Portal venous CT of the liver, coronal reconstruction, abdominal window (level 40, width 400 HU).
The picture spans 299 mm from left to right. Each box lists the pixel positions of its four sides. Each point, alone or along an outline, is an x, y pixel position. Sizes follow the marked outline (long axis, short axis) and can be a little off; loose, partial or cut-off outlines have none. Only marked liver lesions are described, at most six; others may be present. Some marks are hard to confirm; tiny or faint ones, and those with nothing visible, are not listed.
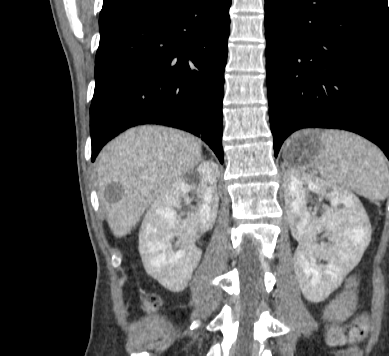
On this image: A round hypoattenuating lesion is seen in the right hepatic lobe; it measures about 1.8 x 1.6 cm on this plane. Its attenuation is about 40 HU; the adjacent liver is about 100 HU. It is well circumscribed. Its outline runs through (110, 181) (120, 182) (123, 186) (124, 191) (122, 197) (116, 202) (109, 202) (103, 197) (103, 190).
IMPRESSION: Round hypoattenuating lesion, 1.8 cm, in the right hepatic lobe.